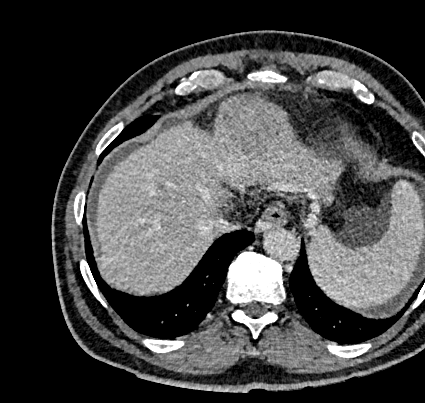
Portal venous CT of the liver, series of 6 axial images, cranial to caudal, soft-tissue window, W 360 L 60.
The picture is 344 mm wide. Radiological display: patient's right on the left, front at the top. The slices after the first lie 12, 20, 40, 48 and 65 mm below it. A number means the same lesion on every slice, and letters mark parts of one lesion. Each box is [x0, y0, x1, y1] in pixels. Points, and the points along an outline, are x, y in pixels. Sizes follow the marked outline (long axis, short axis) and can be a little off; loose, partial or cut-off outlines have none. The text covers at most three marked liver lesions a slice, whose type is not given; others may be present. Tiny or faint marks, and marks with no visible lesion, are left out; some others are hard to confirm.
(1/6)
(1) There is a rounded mildly hypoattenuating mass in the left liver lobe, measuring about 5.3 x 4.7 cm. It measures about 80 HU against about 95 HU in the liver around it. Position: [219, 94, 283, 155].
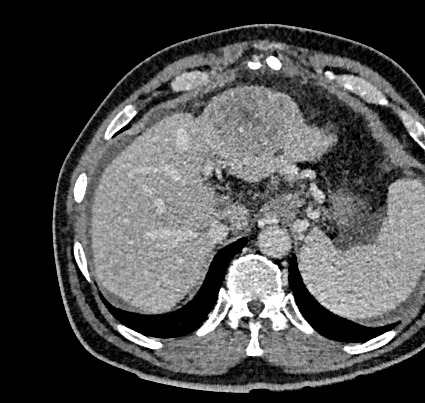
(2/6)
(1) A hypoattenuating mass is seen in the left lobe, abutting the liver capsule; it measures about 7.1 x 5.8 cm on this slice. It measures about 75 HU against about 105 HU in the liver around it. It is partially enhancing, ranging from about 35 to 110 HU. Location on the image: [208, 85, 294, 156].
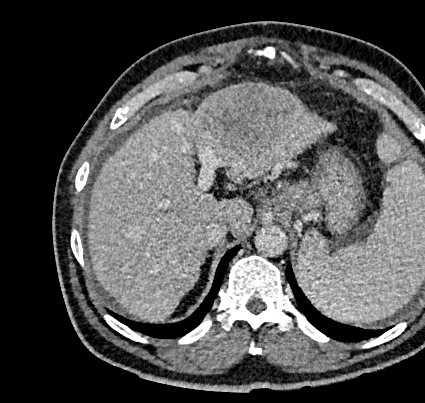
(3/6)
(1) Ovoid hypoattenuating mass in the left lobe, abutting the liver capsule, about 7.7 x 5.8 cm. It is hypoattenuating to the liver parenchyma by about 25 HU (75 versus 100 HU). Position: [202, 82, 295, 154].
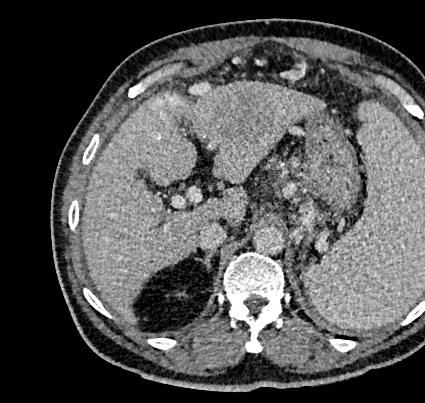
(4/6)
(1) This slice shows a round hypoattenuating mass in the left lobe, about 5.1 x 4.8 cm. Its attenuation is about 80 HU; the adjacent liver is about 100 HU. Position: [214, 85, 275, 146].
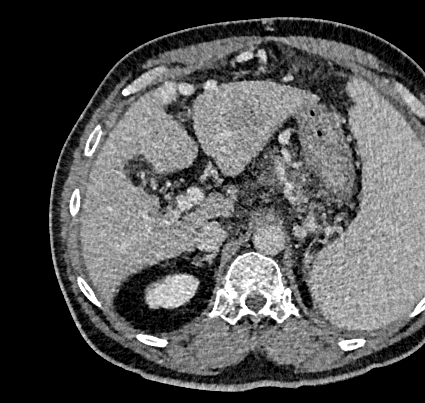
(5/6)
(1) This slice shows a hypoattenuating mass in the left liver lobe. This slice passes near its lower end. It is hypoattenuating to the liver parenchyma by about 20 HU (80 versus 100 HU). Position: (247, 115).
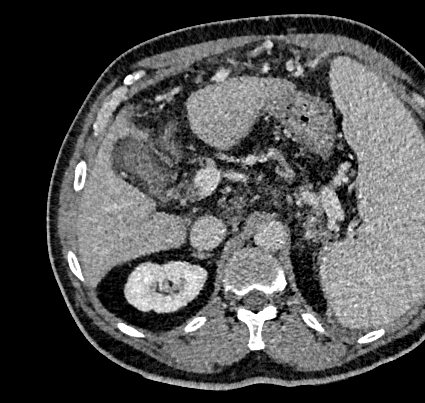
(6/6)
No liver lesion is outlined on this slice.
Summary: One marked liver lesion is seen on these slices in the left lobe.